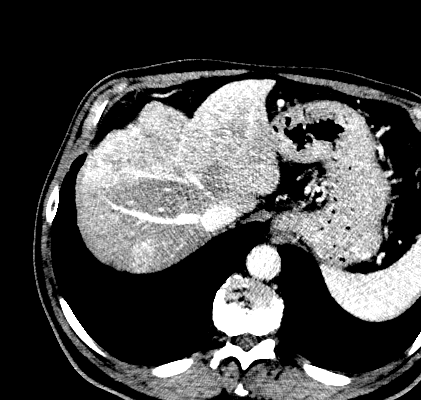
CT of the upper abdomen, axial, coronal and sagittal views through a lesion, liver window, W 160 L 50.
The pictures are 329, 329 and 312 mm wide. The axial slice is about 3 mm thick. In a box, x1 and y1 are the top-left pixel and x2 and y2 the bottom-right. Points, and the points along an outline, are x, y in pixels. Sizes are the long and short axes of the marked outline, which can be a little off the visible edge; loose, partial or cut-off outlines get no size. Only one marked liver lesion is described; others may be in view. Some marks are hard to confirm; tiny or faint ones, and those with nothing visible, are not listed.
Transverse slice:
This slice shows a round hyperattenuating lesion in the right hepatic lobe, posteriorly, about 2.2 x 1.9 cm. Its attenuation is about 95 HU; the adjacent liver is about 70 HU. Outline: 137,245 148,245 153,251 155,257 153,262 147,268 140,271 136,270 132,263 133,249.
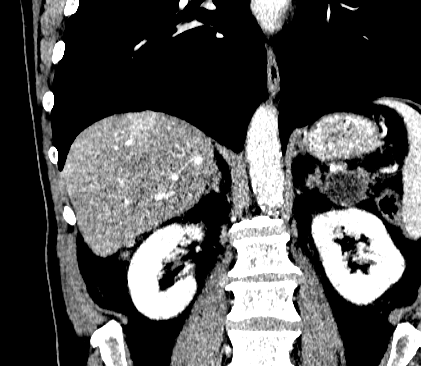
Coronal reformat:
Location on the image: (144, 121).
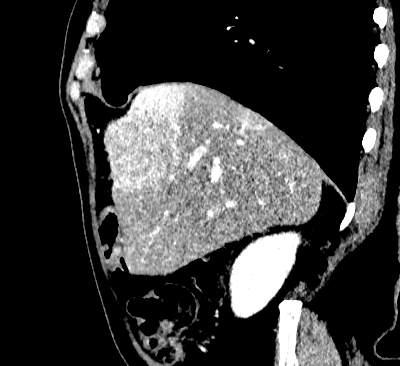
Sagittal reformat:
It lies at (253, 121).
Conclusion: Round hyperattenuating lesion in the right hepatic lobe.